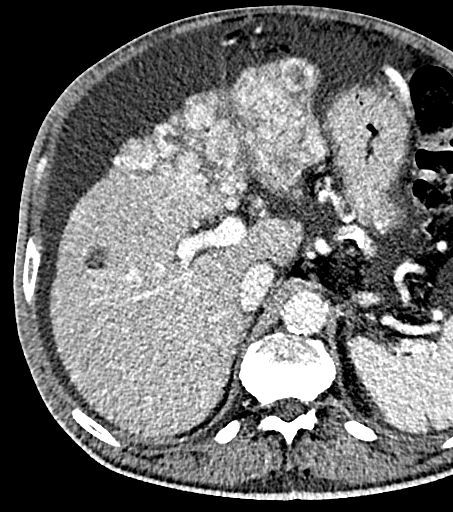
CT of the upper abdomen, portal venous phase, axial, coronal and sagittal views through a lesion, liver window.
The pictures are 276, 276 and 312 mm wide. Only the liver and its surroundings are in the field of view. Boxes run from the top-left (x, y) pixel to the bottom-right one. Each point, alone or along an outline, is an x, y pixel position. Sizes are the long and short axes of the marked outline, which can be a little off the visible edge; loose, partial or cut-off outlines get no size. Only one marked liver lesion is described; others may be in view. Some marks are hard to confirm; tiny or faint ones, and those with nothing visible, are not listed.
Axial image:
Round poorly enhancing, hypoattenuating lesion in the right liver lobe, about 16 x 14 mm. Its attenuation is about 35 HU; the adjacent liver is about 80 HU. Its bounding box is (85, 247) to (108, 268).
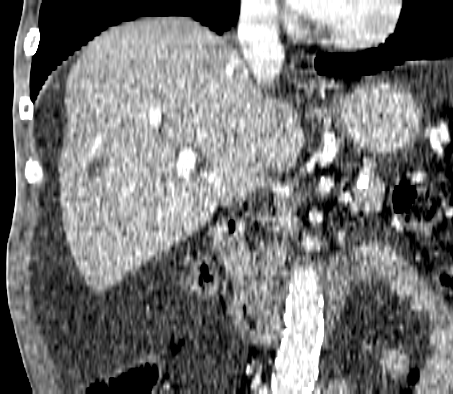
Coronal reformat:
16 x 11 mm. Location on the image: (86, 158) to (108, 176).
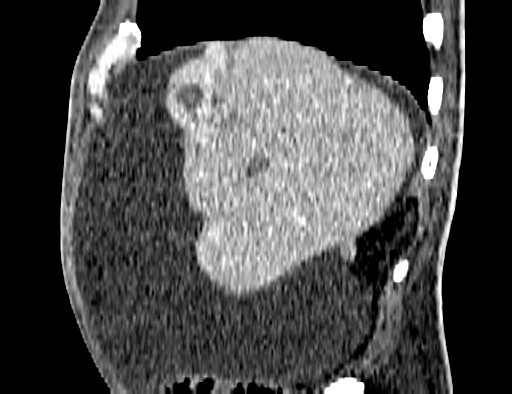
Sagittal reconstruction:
16 x 11 mm. Its bounding box is (246, 158) to (268, 176).
Summary: The lesion is 1.5 x 1.4 x 1.2 cm in extent (transverse x anteroposterior x craniocaudal), about 1.3 mL.